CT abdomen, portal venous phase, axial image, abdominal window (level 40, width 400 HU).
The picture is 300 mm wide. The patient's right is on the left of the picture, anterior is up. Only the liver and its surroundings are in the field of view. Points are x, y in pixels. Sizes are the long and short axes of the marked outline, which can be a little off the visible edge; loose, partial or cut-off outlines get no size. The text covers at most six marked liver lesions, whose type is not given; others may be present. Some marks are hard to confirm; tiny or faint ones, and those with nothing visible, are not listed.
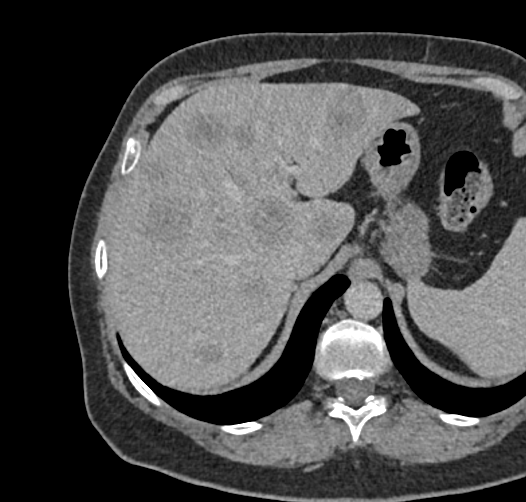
On this image: There are eight marked areas on this slice; they are parts of six liver lesions. (1) Hypoattenuating mass, in the left liver lobe, abutting the liver capsule, at (345, 109). (2a) Round hypoattenuating part, 29 x 28 mm, in the right lobe, at (168, 220). (3) Rounded hypoattenuating lesion, 29 x 26 mm, in the liver, at (272, 222). (2b) Lobulated hypoattenuating, poorly enhancing part in the liver, 41 x 21 mm overall, at (207, 131). (4) 22 x 18 mm hypoattenuating lesion in the liver, at (327, 227). (5) Hypoattenuating lesion in the right lobe, at (258, 293). This slice passes near its upper end. Lesion 1 is hypoattenuating to the liver parenchyma by about 20 HU (60 versus 80 HU). It could be a cluster of lesions or two adjacent lesions that have merged.
IMPRESSION: Multiple liver lesions in both lobes. All are hypoattenuating to the liver.